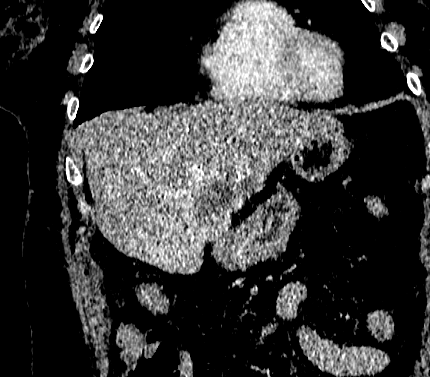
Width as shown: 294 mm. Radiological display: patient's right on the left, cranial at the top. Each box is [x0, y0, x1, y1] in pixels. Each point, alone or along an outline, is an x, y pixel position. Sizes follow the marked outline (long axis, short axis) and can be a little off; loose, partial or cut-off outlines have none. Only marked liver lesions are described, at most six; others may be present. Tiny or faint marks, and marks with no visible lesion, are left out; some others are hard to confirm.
CT abdomen, coronal reformatted image, narrow liver window (level 50, width 160 HU).
{"findings": "A hypoattenuating mass is seen in the left lobe.", "appearance": "It is hypoattenuating to the liver parenchyma by about 30 HU (40 versus 70 HU).", "position": "(221, 194).", "impression": "Hypoattenuating mass in the left lobe on this plane."}